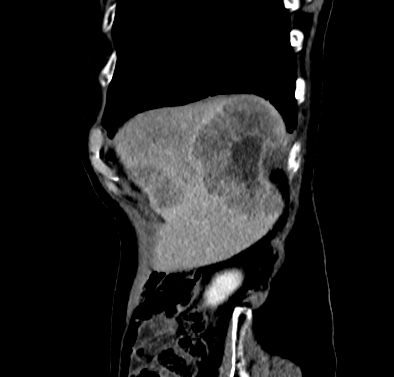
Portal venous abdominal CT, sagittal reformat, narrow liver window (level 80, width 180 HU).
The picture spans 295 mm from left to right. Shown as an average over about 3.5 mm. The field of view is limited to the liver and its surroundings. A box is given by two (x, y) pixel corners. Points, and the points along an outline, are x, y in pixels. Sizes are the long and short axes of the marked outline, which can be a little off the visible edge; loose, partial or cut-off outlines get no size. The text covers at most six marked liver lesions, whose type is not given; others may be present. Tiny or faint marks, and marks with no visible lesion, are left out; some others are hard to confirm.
Description: Two focal liver lesions are marked on this plane. (1) Lobulated hypoattenuating lesion in the right hepatic lobe, 94 by 68 mm overall, within (193, 99)-(279, 216). (2) Hypoattenuating mass in the right lobe, at (166, 194). This plane passes near its edge. Lesion 1's attenuation is about 60 HU; the adjacent liver is about 85 HU. It enhances only in part, measuring from about 25 to 75 HU. Its outline is notched, as when neighboring lesions touch.
Summary: Multiple liver lesions in the right lobe, up to 9.4 cm here.